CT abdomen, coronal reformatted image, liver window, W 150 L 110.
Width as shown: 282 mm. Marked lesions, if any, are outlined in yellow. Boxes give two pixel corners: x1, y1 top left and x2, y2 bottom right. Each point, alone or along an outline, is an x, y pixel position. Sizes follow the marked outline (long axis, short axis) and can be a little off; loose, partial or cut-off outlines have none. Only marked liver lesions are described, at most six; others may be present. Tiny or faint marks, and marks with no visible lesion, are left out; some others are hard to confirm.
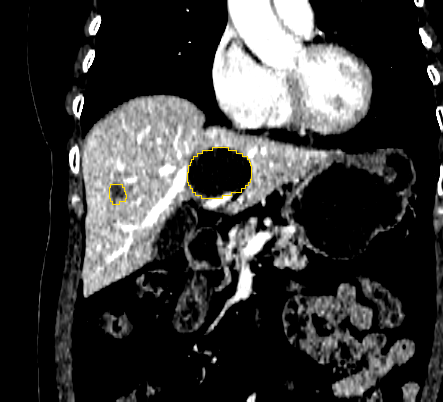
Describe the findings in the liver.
This plane shows two marked liver lesions. (1) Ovoid hypoattenuating lesion, 41 by 31 mm, in the liver, at (212, 174). (2) 13 by 11 mm rounded hypoattenuating focal lesion in the right lobe, at (117, 193).
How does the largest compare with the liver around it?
Lesion 1 is well circumscribed.